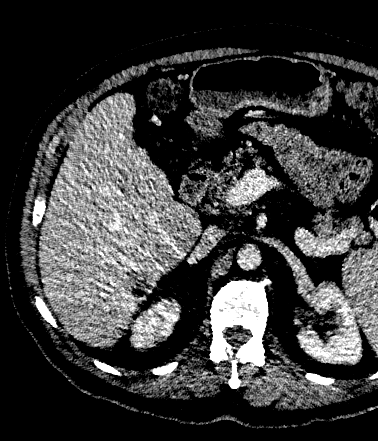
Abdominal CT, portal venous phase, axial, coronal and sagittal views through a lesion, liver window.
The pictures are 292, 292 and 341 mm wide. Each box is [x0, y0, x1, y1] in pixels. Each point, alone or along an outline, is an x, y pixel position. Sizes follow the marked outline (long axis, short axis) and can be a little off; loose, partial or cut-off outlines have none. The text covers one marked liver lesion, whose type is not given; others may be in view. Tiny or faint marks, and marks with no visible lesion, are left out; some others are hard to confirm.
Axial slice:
Hypoattenuating lesion in the right liver lobe, posteriorly. It is hypoattenuating to the liver parenchyma by about 55 HU (50 versus 105 HU). It is heterogeneous. Position: (140, 284).
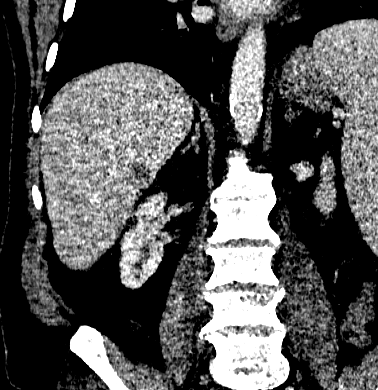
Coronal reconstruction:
19 by 18 mm. Its bounding box is [128, 163, 151, 185].
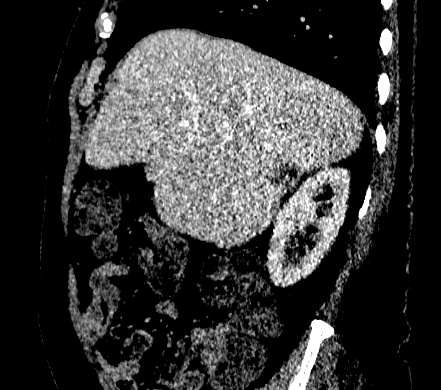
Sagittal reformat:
22 by 18 mm. Its bounding box is [271, 163, 297, 185].
Impression: Hypoattenuating lesion in the right liver lobe.